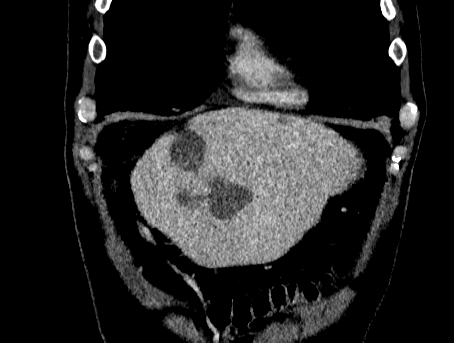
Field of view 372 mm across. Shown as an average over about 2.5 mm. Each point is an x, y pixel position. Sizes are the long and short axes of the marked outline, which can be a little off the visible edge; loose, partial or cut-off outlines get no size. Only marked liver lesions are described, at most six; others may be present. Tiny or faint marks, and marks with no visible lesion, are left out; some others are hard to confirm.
Portal venous abdominal CT, coronal reformatted image, liver window.
Findings: This plane shows three marked areas, which belong to two liver lesions. (1a) Lobulated hypoattenuating, poorly enhancing part mainly in the left lobe, 62 by 35 mm overall, at (225, 199). (1b) Poorly enhancing, hypoattenuating part in the liver, at (188, 153). (2) Hypoattenuating lesion in the left hepatic lobe, at (280, 120). Part 1a's attenuation is about 50 HU; the adjacent liver is about 105 HU. It may consist of adjoining lesions.
Conclusion: Multiple liver lesions. All are hypoattenuating to the liver.